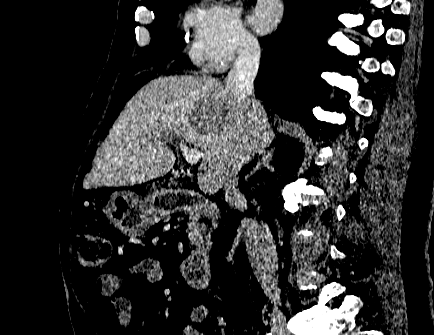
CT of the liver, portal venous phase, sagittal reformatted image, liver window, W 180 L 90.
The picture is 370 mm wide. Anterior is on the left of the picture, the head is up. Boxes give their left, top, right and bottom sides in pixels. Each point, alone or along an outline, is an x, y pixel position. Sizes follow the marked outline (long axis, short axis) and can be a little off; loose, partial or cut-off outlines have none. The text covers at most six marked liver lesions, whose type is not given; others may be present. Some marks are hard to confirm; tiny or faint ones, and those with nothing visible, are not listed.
On this image: There is a rounded hypoattenuating lesion mostly in the left hepatic lobe, measuring about 35 by 33 mm. It measures about 75 HU against about 100 HU in the liver around it. Its edge follows (207, 96) (223, 102) (227, 109) (227, 114) (225, 119) (222, 120) (223, 126) (220, 131) (203, 134) (195, 131) (189, 121) (189, 114) (194, 103) (200, 97).
Summary: Rounded hypoattenuating lesion, 3.5 cm, mostly in the left hepatic lobe.